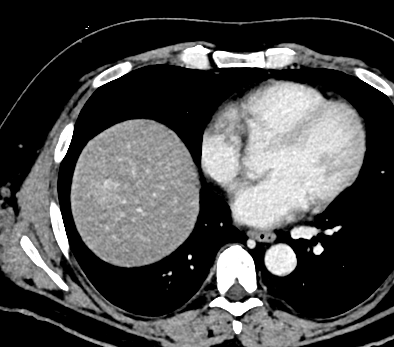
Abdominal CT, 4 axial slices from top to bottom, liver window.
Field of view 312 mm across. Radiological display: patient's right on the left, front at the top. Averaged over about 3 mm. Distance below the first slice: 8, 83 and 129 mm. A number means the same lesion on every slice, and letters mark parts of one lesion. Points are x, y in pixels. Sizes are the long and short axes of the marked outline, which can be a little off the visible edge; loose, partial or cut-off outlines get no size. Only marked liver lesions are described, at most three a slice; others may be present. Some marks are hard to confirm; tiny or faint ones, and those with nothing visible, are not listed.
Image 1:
(1) A slightly hyperattenuating focal lesion is seen in the right liver lobe. It measures about 85 HU against about 70 HU in the liver around it. Position: (107, 194).
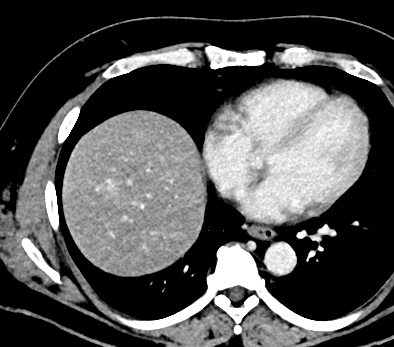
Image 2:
(1) There is a hyperattenuating lesion in the right lobe. It is hyperattenuating to the liver parenchyma by about 25 HU (95 versus 70 HU). It lies at (106, 187).
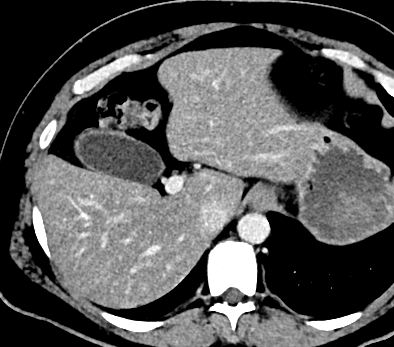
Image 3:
No marked lesion here. Liver attenuation is about 70 HU.
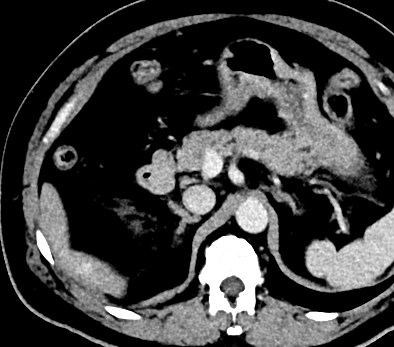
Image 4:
(2) A hyperattenuating lesion is seen in the right lobe, posteriorly; it measures about 16 x 12 mm on this slice. It is hyperattenuating to the liver parenchyma by about 30 HU (100 versus 70 HU). It lies at (85, 270).
Conclusion: The scan holds two marked liver lesions in the right lobe.